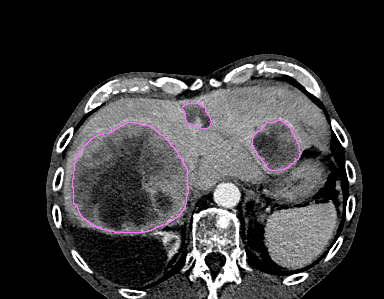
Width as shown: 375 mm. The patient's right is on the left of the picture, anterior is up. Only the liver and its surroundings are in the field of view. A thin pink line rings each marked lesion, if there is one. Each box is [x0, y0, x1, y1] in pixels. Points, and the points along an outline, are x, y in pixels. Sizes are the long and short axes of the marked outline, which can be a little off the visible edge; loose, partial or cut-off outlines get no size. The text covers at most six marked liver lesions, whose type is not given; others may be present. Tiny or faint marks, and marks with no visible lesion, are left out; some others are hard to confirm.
CT abdomen with intravenous contrast, portal venous phase, axial image, narrow liver window (level 90, width 180 HU).
Three marked liver lesions are seen on this slice. (1) 115 by 109 mm rounded hypoattenuating mass mainly in the right lobe, at (132, 180). (2) 48 by 46 mm round hypoattenuating, poorly enhancing lesion in the left hepatic lobe, at (276, 145). (3) 31 by 21 mm ovoid hypoattenuating mass in the left liver lobe, at (196, 115). Lesion 1's attenuation is about 55 HU; the adjacent liver is about 100 HU. It enhances only in part, measuring from about 20 to 90 HU.